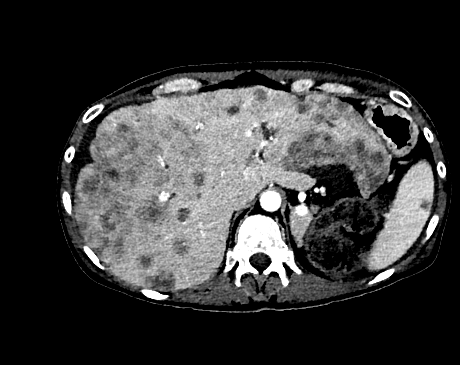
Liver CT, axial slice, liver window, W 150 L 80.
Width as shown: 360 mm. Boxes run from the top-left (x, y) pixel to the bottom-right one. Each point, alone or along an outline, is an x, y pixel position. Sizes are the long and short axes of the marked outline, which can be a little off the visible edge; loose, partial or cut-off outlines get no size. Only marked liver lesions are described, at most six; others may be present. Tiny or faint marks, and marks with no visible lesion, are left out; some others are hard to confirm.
- Findings: There are at least 12 marked areas on this slice; they are parts of at least nine liver lesions. (1a) Large slightly hypoattenuating part, mainly in the right lobe, at (129, 154). (2a) Large hypoattenuating part mostly in the left hepatic lobe, at (314, 147). (3) 2.3 x 1.6 cm oval hypoattenuating lesion in the right lobe, toward the back, within (145, 271) to (174, 290). (2b) Faintly hypoattenuating part in the left liver lobe, at (335, 110). (4) Round hypoattenuating focal lesion, 1.4 x 1.2 cm, in the right hepatic lobe, posteriorly, within (174, 239) to (189, 254). (1b) Rounded hypoattenuating part, 1.3 x 1.2 cm, in the right liver lobe, within (189, 171) to (203, 186).
- Appearance: Part 1a is hypoattenuating to the liver parenchyma by about 15 HU (85 versus 100 HU). It could be a cluster of lesions or two adjacent lesions that have merged.
- Impression: Multiple liver lesions in both lobes. All are hypoattenuating to the liver.